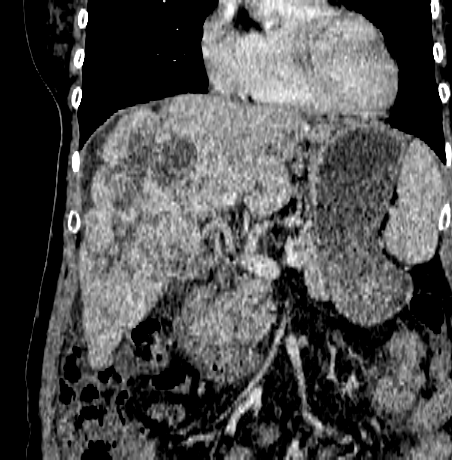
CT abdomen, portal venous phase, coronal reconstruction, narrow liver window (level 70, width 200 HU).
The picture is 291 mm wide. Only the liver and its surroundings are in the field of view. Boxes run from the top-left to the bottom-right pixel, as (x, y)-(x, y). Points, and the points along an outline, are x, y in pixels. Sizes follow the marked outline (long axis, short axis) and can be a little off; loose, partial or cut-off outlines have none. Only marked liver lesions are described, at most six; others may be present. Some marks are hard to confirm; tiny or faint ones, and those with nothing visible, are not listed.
At least two marked liver lesions are seen on this plane. (1) Large hypoattenuating lesion mainly in the right lobe, at (152, 152). (2) Mildly hypoattenuating lesion in the liver, at (276, 152). This plane passes near its edge. Lesion 1 is hypoattenuating to the liver parenchyma by about 30 HU (60 versus 90 HU). It enhances only in part, measuring from about 25 to 100 HU. Its outline is notched, as when neighboring lesions touch.